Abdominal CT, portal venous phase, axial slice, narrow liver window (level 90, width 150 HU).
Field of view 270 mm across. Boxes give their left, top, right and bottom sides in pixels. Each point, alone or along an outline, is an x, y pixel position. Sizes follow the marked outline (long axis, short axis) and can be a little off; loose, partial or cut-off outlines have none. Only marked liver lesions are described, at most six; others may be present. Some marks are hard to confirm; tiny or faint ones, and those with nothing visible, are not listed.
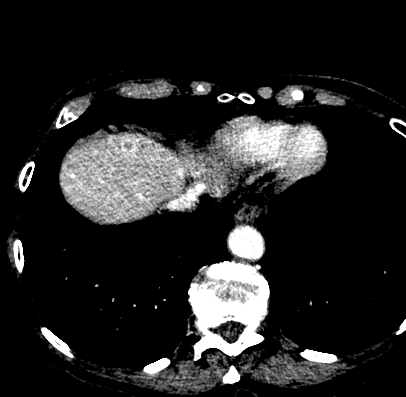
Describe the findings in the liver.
A hypoattenuating focal lesion is seen in the liver.
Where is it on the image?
Position: (128, 146).